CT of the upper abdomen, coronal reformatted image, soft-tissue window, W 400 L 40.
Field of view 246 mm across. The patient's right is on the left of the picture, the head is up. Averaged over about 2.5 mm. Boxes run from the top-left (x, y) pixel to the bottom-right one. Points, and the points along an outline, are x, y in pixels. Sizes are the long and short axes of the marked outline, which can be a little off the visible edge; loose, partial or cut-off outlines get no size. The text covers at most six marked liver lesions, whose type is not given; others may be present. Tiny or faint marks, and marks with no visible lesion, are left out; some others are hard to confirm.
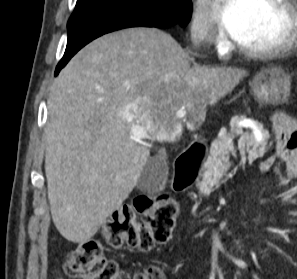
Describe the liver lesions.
This plane shows a large hypoattenuating lesion in the liver.
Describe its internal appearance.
Its attenuation is about 50 HU; the adjacent liver is about 80 HU. It may consist of adjoining lesions.
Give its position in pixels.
It lies at (164, 100).